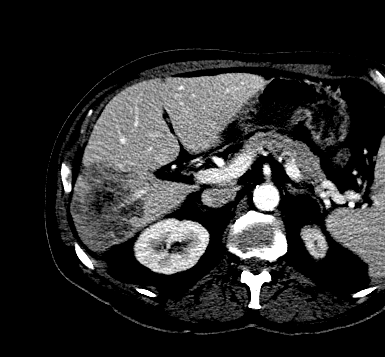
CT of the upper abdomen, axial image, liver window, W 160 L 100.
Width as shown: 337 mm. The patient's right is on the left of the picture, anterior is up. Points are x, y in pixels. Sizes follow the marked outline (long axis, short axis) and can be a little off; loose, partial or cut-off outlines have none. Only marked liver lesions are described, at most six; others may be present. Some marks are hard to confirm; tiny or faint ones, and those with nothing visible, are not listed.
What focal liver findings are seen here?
There is a hypoattenuating mass lesion in the right lobe, measuring about 7.2 x 5.5 cm.
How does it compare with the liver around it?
It measures about 70 HU against about 105 HU in the liver around it.